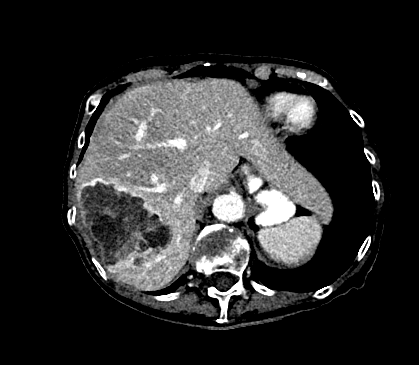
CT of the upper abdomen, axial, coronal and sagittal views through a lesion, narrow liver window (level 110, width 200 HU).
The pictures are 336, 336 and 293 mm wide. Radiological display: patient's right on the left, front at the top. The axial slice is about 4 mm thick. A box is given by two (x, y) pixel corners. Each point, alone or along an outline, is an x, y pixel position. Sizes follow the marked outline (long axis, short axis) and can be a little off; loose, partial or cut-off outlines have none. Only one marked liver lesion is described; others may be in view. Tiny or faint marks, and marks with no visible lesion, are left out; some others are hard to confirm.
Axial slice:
This slice shows a hypoattenuating lesion in the right hepatic lobe, about 8.1 x 5.9 cm. It is hypoattenuating to the liver parenchyma by about 80 HU (55 versus 135 HU). It is heterogeneous, ranging from about 25 to 105 HU. Its margin is well defined. Position: (81, 183)-(170, 265).
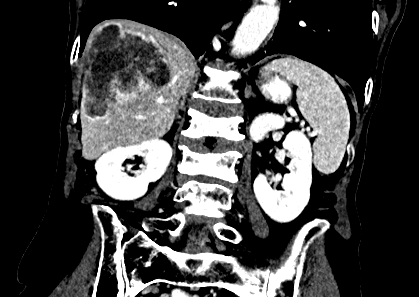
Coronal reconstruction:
7.7 x 6.9 cm. It lies within (84, 24)-(170, 116).
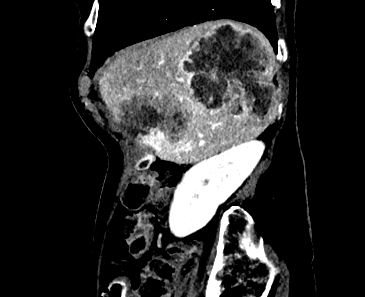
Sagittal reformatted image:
Location on the image: (228, 68).
IMPRESSION: Hypoattenuating lesion in the right hepatic lobe.